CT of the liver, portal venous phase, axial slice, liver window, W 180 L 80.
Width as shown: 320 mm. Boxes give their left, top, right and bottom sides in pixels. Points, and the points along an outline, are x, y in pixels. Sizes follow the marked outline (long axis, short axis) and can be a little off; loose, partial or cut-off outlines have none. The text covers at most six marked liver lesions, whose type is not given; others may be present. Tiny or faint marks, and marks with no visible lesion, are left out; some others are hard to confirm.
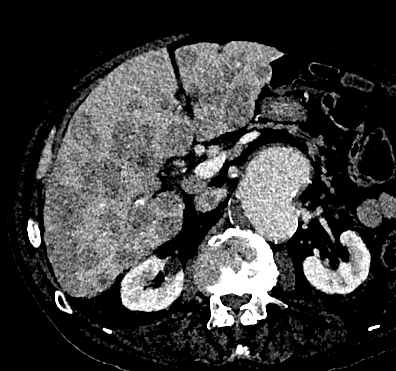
This slice shows eight marked areas, which belong to two liver lesions. (1a) Large hypoattenuating part, in the right liver lobe, at (101, 178). (1b) Large faintly hypoattenuating part, in the left lobe, at (226, 97). (1c) Large hypoattenuating part in the right lobe, abutting the liver capsule, at (163, 215). (1d) Slightly hypoattenuating part, 1.8 x 1.6 cm, in the liver, outline (175, 127) (185, 131) (188, 141) (185, 146) (176, 148) (171, 145) (168, 138) (168, 134) (170, 130). (1e) Rounded hypoattenuating part, 1.8 x 1.6 cm, in the left lobe, outline (186, 47) (195, 47) (198, 50) (197, 58) (195, 62) (191, 65) (184, 65) (179, 57) (179, 51). (1f) 1.5 x 1.2 cm hypoattenuating part in the liver, outline (163, 96) (172, 99) (174, 103) (174, 108) (172, 110) (162, 110) (159, 107) (158, 101). Part 1a's attenuation is about 70 HU; the adjacent liver is about 95 HU. Its outline is notched, as when neighboring lesions touch.